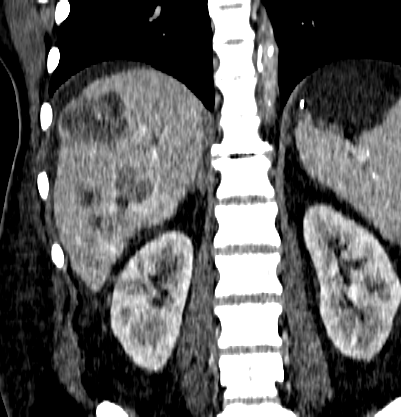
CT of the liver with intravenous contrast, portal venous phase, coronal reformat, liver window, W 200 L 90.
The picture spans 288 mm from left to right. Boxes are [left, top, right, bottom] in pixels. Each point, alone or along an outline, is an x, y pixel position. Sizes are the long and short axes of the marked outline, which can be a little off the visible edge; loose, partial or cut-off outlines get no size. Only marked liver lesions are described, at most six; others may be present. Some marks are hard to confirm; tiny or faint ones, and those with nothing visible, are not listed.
Description: This plane shows four marked liver lesions. (1) 48 by 39 mm poorly enhancing, hypoattenuating mass lesion in the right lobe, within [61, 92, 126, 144]. (2) Round hypoattenuating lesion, 32 by 27 mm, in the right lobe, within [116, 167, 152, 210]. (3) Hypoattenuating focal lesion in the right hepatic lobe, at (85, 195). (4) 12 by 10 mm rounded hypoattenuating, poorly enhancing lesion in the right hepatic lobe, within [89, 214, 101, 227]. Lesion 1 is hypoattenuating to the liver parenchyma by about 50 HU (55 versus 105 HU).
Summary: Multiple liver lesions in the right lobe, up to 4.8 cm here. All are hypoattenuating to the liver.